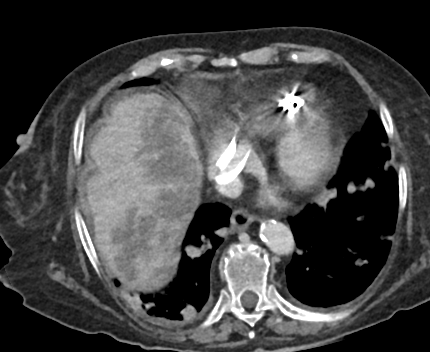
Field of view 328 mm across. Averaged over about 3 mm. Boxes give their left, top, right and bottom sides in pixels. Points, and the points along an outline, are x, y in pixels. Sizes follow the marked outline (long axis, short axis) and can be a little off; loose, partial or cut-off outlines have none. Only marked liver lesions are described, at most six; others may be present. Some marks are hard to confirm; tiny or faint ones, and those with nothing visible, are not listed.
CT of the liver, portal venous phase, axial slice, soft-tissue window.
- Findings: A large lobulated hypoattenuating lesion is seen mostly in the right hepatic lobe. It is larger on the slices below.
- Appearance: It measures about 55 HU against about 105 HU in the liver around it. It is partially enhancing, ranging from about 30 to 90 HU. It could be a cluster of lesions or two adjacent lesions that have merged.
- Position: It lies at (149, 234).
- Impression: Large lobulated hypoattenuating lesion mostly in the right hepatic lobe.